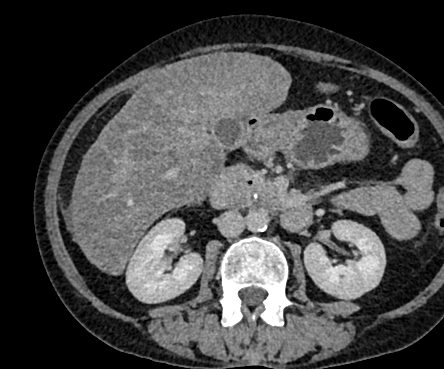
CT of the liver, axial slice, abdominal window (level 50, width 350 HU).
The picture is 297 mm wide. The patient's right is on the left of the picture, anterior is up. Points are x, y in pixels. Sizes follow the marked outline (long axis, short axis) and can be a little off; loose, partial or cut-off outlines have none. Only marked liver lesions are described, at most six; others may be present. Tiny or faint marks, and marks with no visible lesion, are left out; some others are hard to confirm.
Findings: This slice shows two marked liver lesions. (1) Large heterogeneous lesion mainly in the right lobe, subcapsular, at (100, 206). (2) Hypoattenuating lesion, in the liver, at (210, 158). Lesion 1's outline is notched, as when neighboring lesions touch.
Summary: Multiple liver lesions.